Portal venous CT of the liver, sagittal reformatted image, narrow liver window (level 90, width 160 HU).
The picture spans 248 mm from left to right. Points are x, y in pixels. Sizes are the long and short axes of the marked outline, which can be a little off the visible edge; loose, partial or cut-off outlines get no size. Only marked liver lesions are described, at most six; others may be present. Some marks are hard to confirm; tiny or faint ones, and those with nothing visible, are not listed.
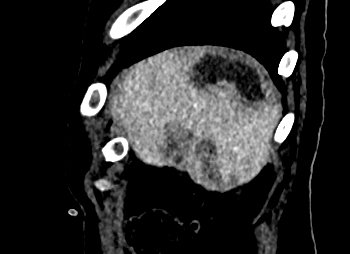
FINDINGS: This plane shows two marked liver lesions. (1) Lobulated hypoattenuating mass, 66 by 29 mm overall, in the right liver lobe, subcapsular, at (181, 146). (2) Hypoattenuating lesion in the right lobe, 56 by 30 mm overall, at (213, 68). Lesion 1 is hypoattenuating to the liver parenchyma by about 30 HU (80 versus 110 HU). Its outline is notched, as when neighboring lesions touch.
Impression: Two liver lesions in the right lobe, the largest 6.6 cm on this plane.